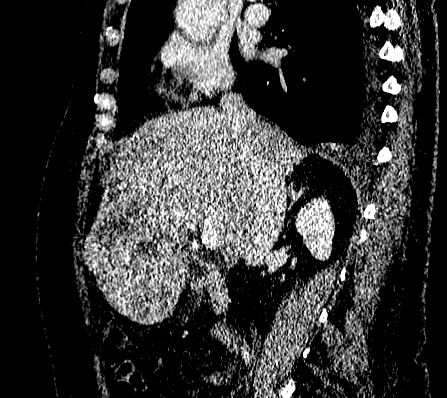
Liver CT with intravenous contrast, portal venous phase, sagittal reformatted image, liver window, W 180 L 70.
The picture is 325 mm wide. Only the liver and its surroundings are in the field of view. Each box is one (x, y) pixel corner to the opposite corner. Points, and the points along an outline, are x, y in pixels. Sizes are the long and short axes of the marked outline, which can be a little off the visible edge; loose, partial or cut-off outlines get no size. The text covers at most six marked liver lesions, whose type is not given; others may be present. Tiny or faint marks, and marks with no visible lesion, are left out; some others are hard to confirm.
Findings: Three focal liver lesions are marked on this plane. (1) Large lobulated hypoattenuating mass in the left lobe, subcapsular, at (122, 224). (2) Heterogeneously enhancing lesion, in the liver, at (159, 300). (3) Hypoattenuating lesion in the left lobe, at (138, 153). This plane passes near its edge. Lesion 1 is hypoattenuating to the liver parenchyma by about 30 HU (55 versus 85 HU). It enhances only in part, measuring from about 5 to 105 HU. It may consist of adjoining lesions.
Summary: Three liver lesions on this plane.